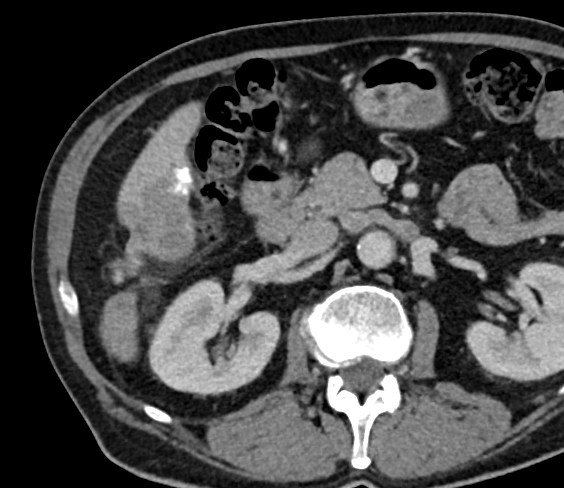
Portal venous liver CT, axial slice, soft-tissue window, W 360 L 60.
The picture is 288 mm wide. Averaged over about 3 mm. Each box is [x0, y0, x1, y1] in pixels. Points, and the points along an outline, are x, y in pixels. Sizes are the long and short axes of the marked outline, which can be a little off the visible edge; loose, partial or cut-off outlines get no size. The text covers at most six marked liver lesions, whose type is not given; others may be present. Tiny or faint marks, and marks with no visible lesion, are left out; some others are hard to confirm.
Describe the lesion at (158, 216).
Mass lesion in the right hepatic lobe, subcapsular. This slice passes near its lower end.
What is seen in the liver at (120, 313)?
Lesion in the right liver lobe. This slice passes near its lower end.